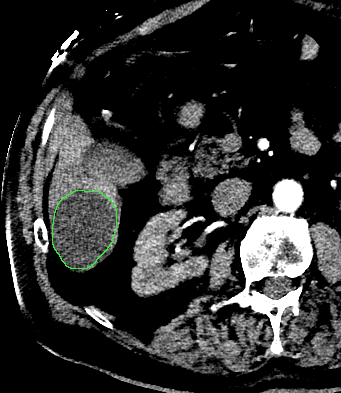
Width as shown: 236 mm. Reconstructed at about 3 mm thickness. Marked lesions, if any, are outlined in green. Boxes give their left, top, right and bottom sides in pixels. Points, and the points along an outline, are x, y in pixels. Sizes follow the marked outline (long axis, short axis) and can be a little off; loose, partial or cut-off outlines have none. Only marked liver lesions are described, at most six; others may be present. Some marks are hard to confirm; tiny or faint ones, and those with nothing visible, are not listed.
CT of the upper abdomen, axial image, liver window, W 150 L 40.
{"findings": "This slice shows a hypoattenuating lesion in the right lobe, about 55 by 43 mm.", "appearance": "It measures about 15 HU against about 45 HU in the liver around it.", "impression": "Hypoattenuating lesion in the right lobe, up to 5.5 cm here."}